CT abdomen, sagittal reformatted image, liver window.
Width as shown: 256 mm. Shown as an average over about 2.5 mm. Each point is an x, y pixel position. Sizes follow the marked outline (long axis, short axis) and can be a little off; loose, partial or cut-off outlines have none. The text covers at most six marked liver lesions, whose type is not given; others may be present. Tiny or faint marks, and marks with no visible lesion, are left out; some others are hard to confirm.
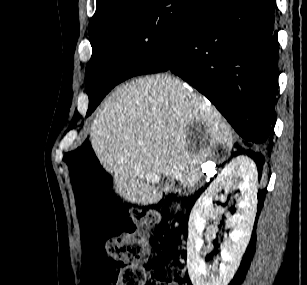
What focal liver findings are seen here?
This plane shows two marked areas that join into one lesion outside it. (1a) Ovoid hypoattenuating part, 29 x 22 mm, in the right lobe, toward the back, at (198, 138). (1b) Hypoattenuating part, 14 x 12 mm, in the right liver lobe, toward the back, at (219, 151).
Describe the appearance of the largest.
Part 1a measures about 55 HU against about 95 HU in the liver around it.